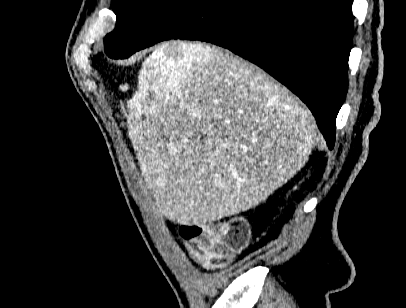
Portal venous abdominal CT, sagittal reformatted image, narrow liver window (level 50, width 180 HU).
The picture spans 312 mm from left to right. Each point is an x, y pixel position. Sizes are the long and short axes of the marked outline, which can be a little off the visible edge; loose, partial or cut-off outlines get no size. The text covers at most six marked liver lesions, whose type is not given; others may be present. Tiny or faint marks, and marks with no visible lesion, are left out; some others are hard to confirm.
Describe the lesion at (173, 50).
Rounded focal lesion in the right liver lobe, subcapsular, about 15 x 13 mm.
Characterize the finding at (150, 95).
Hypoattenuating focal lesion in the right hepatic lobe. This plane passes near its edge.